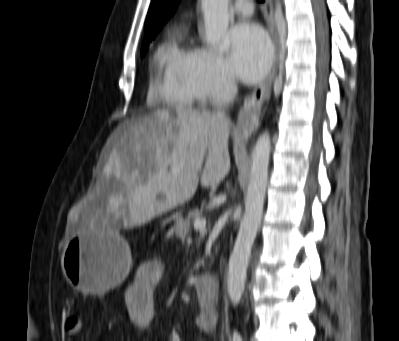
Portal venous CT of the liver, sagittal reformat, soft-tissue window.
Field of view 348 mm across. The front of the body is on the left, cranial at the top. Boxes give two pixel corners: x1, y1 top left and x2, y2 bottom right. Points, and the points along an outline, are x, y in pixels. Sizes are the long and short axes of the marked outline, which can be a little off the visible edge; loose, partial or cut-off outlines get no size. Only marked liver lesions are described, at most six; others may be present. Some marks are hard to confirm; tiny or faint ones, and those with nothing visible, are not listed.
This plane shows two marked liver lesions. (1) Large hypoattenuating mass lesion in the left liver lobe, abutting the liver capsule, at (143, 145). (2) 1.0 x 0.8 cm hypoattenuating lesion in the left hepatic lobe, outline 158,192 162,192 162,194 165,195 164,202 161,202 160,199 156,199 156,195 158,194. Lesion 1's attenuation is about 45 HU; the adjacent liver is about 90 HU. It enhances only in part, measuring from about 20 to 80 HU. It could be a cluster of lesions or two adjacent lesions that have merged.